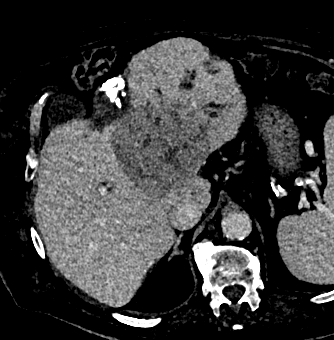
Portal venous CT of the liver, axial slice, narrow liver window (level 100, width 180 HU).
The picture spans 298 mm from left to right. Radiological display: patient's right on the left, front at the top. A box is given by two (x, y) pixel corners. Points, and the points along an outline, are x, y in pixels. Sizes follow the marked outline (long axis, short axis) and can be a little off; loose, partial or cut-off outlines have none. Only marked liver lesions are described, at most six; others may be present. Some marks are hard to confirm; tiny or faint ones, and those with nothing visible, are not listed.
There is a large hypoattenuating lesion in the liver. It is hypoattenuating to the liver parenchyma by about 25 HU (75 versus 100 HU). It is heterogeneous, ranging from about 35 to 95 HU. A markedly hyperattenuating focus of over 1000 HU lies within it at (111, 92). It lies at (160, 147).